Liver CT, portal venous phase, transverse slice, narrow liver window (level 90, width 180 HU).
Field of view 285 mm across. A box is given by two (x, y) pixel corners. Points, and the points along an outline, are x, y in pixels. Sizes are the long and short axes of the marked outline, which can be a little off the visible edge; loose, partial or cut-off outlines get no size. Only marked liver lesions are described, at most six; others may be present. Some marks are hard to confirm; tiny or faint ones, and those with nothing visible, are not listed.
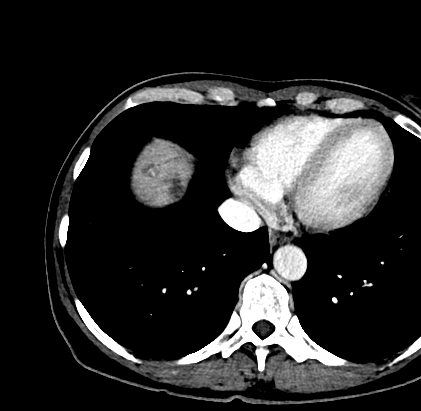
- Findings: There is a hypoattenuating, poorly enhancing lesion in the liver. It is larger on the slices below.
- Appearance: It measures about 50 HU against about 100 HU in the liver around it.
- Position: (174, 183).
- Impression: Hypoattenuating, poorly enhancing lesion in the liver on this slice.